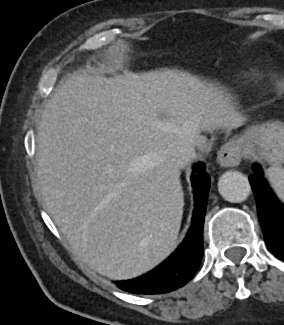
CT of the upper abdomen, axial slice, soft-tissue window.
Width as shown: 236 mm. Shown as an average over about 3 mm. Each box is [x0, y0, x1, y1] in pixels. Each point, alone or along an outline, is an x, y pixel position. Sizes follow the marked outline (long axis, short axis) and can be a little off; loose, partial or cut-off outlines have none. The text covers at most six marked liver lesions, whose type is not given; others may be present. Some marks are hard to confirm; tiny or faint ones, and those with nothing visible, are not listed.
{"findings": "This slice shows a hypoattenuating lesion in the liver. This slice passes near its lower end.", "position": "(163, 116).", "impression": "Hypoattenuating lesion in the liver on this slice."}